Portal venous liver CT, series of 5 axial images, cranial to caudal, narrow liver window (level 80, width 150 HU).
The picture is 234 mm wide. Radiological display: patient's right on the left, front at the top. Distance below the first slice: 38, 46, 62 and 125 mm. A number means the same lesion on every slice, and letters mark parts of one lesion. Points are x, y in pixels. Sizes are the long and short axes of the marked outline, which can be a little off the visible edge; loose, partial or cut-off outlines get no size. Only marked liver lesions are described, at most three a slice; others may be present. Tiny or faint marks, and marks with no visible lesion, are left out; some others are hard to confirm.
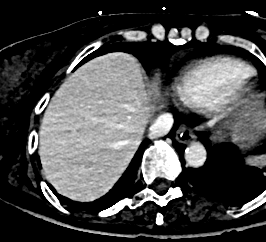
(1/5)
No liver lesion is outlined on this slice.
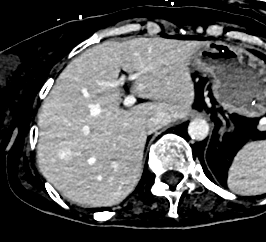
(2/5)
(1) Round hyperattenuating lesion in the right lobe, about 12 x 11 mm. Its attenuation is about 135 HU; the adjacent liver is about 105 HU. Position: (64, 154).
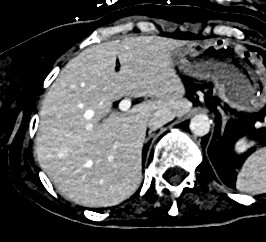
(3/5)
(1) There is a hyperattenuating focal lesion in the right hepatic lobe, measuring about 10 x 9 mm. It is hyperattenuating to the liver parenchyma by about 25 HU (130 versus 105 HU). It lies at (62, 154).
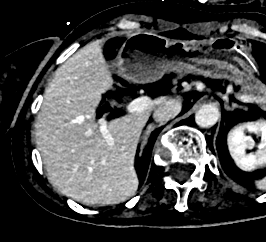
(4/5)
No focal liver lesion is marked on this slice.
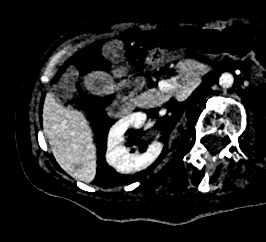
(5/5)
(2) A rounded hypoattenuating lesion is seen in the right lobe, toward the back; it measures about 10 x 8 mm on this slice. Its attenuation is about 80 HU; the adjacent liver is about 110 HU. It lies at (77, 166).
IMPRESSION: The scan holds two marked liver lesions in the right lobe.